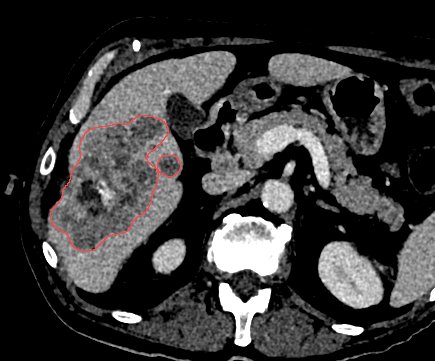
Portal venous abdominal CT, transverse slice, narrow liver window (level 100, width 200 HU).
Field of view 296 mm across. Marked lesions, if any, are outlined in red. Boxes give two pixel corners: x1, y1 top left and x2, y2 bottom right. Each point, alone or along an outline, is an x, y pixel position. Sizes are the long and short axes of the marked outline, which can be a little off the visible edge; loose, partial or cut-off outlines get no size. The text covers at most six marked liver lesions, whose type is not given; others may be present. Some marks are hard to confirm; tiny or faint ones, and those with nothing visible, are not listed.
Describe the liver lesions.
This slice shows two marked areas that join into one lesion outside it. (1a) Hypoattenuating part, 104 x 59 mm, in the right liver lobe, at (113, 183). (1b) 15 x 14 mm poorly enhancing, hypoattenuating part in the right hepatic lobe, at (168, 165).
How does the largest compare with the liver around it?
Part 1a is hypoattenuating to the liver parenchyma by about 35 HU (75 versus 110 HU). It shows heterogeneous contrast enhancement, from about 40 to 110 HU.